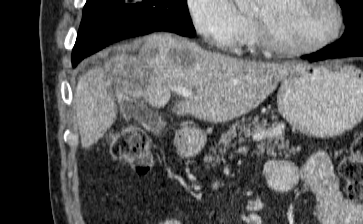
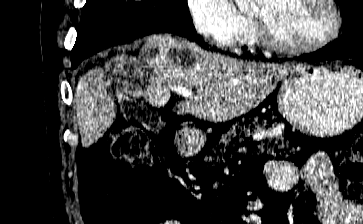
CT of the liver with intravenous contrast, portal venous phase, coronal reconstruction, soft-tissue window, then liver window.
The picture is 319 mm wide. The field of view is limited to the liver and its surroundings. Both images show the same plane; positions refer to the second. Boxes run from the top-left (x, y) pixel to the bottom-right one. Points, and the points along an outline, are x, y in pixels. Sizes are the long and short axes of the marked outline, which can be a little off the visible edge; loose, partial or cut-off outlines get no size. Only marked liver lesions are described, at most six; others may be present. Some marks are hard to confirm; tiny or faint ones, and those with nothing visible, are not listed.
One marked liver lesion appears as two separate parts on this plane. (1a) Large lobulated hypoattenuating part in the right lobe, at (128, 72). (1b) Poorly enhancing, hypoattenuating part in the liver, at (181, 54). Part 1a is hypoattenuating to the liver parenchyma by about 40 HU (50 versus 90 HU). It enhances only in part, measuring from about 20 to 85 HU. It could be a cluster of lesions or two adjacent lesions that have merged.